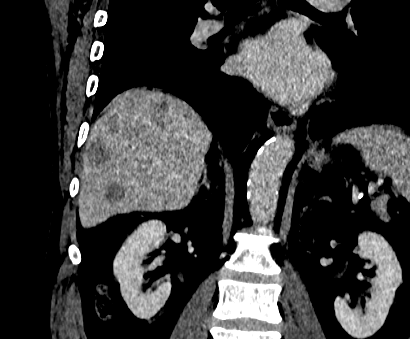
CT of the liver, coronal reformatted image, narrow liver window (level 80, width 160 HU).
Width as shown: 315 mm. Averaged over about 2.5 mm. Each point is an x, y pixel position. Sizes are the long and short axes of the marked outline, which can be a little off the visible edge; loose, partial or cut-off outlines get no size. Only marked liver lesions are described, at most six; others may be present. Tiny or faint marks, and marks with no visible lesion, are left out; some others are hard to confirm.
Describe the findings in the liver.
At least three marked liver lesions are seen on this plane. (1) Oval hypoattenuating lesion, 20 by 15 mm, in the right hepatic lobe, at (98, 153). (2) Rounded hypoattenuating lesion, 17 by 15 mm, in the right liver lobe, at (114, 192). (3) Hypoattenuating lesion, in the right lobe, at (161, 106).
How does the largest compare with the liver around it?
Lesion 1 measures about 60 HU against about 85 HU in the liver around it.